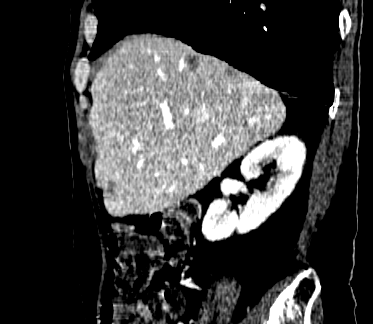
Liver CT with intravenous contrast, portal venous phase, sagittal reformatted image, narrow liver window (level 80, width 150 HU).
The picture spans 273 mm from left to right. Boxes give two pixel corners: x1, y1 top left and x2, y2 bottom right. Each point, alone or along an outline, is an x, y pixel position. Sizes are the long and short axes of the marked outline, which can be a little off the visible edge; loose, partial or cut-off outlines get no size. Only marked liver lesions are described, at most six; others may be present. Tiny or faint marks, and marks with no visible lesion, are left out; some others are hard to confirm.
Three focal liver lesions are marked on this plane. (1) Poorly enhancing, hypoattenuating lesion, 11 x 9 mm, in the right lobe, within x1=186 y1=54 x2=197 y2=68. (2) Hypoattenuating lesion, 9 mm, in the liver, within x1=107 y1=182 x2=117 y2=192. (3) 6 x 4 mm hypoattenuating lesion in the right lobe, within x1=226 y1=70 x2=233 y2=74. At this size, lesion 3 is too small to characterize. Lesion 1 is hypoattenuating to the liver parenchyma by about 40 HU (60 versus 100 HU).